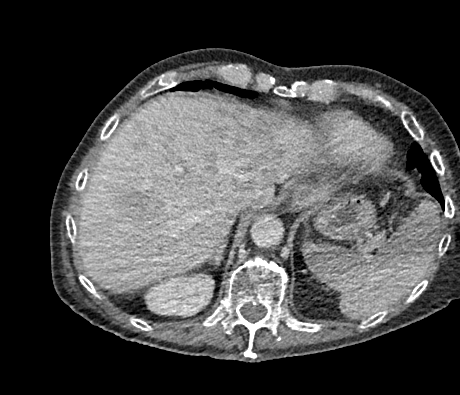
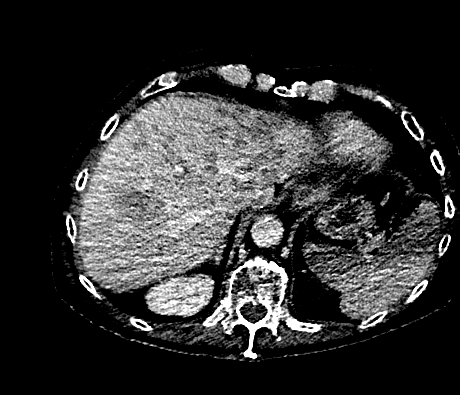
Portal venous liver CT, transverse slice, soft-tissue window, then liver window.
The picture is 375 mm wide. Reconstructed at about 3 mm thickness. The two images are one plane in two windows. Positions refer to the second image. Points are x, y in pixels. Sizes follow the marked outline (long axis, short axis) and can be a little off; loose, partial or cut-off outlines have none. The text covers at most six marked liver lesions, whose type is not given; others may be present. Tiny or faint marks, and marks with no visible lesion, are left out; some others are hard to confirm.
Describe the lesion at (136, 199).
Hypoattenuating focal lesion in the right hepatic lobe. This slice passes near its upper end. Its attenuation is about 75 HU; the adjacent liver is about 100 HU.
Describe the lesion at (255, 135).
Large lobulated hypoattenuating lesion in the left liver lobe. Its attenuation is about 85 HU; the adjacent liver is about 105 HU. It could be a cluster of lesions or two adjacent lesions that have merged.